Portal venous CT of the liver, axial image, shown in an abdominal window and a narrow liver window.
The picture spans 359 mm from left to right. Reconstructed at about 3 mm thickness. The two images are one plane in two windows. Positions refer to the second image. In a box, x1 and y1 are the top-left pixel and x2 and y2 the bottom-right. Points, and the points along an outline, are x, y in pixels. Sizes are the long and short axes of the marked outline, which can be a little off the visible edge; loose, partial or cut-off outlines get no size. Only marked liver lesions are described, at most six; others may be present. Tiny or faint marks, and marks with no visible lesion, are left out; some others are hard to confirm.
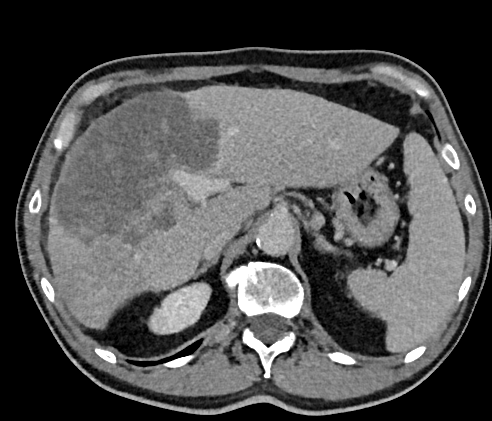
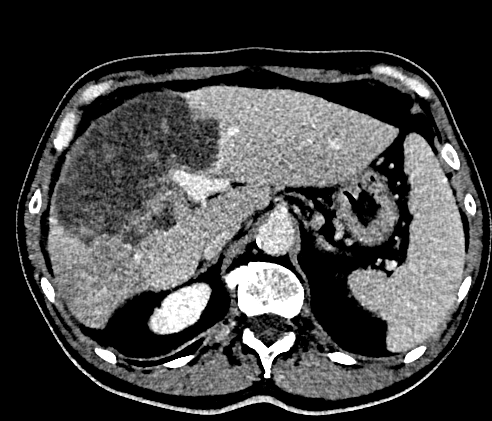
Poorly enhancing, hypoattenuating lesion mainly in the right lobe, about 137 by 95 mm. Its attenuation is about 35 HU; the adjacent liver is about 90 HU. Location on the image: x1=54 y1=93 x2=217 y2=253.